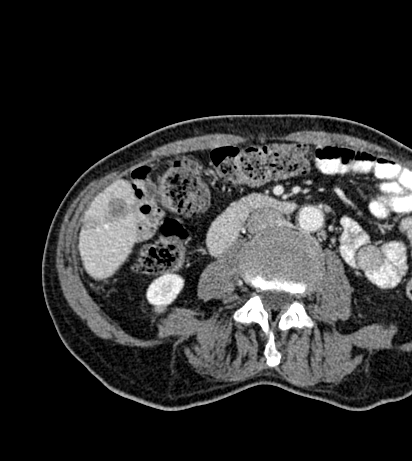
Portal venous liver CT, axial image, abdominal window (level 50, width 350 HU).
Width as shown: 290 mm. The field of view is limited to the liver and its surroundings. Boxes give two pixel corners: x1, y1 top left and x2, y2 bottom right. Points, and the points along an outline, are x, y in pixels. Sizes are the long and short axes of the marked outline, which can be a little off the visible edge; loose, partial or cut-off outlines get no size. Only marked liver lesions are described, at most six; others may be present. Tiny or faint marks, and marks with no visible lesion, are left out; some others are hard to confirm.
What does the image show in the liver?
There is a round hypoattenuating lesion in the right lobe, measuring about 1.6 x 1.5 cm.
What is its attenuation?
Its attenuation is about 60 HU; the adjacent liver is about 125 HU.
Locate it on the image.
Location on the image: x1=107 y1=198 x2=127 y2=218.